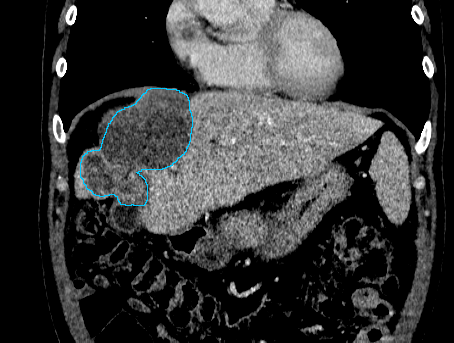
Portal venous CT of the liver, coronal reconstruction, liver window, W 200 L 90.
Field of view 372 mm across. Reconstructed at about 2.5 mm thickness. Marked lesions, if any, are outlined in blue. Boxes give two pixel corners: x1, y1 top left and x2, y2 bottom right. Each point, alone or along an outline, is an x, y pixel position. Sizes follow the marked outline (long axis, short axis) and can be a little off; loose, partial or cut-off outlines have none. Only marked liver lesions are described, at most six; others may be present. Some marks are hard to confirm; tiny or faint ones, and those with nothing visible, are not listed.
- Findings: This plane shows a hypoattenuating, poorly enhancing mass mostly in the right hepatic lobe, about 11.1 x 6.0 cm overall.
- Appearance: It measures about 50 HU against about 95 HU in the liver around it. Its outline is notched, as when neighboring lesions touch.
- Impression: Hypoattenuating, poorly enhancing mass mostly in the right hepatic lobe, 11.1 cm on this plane.